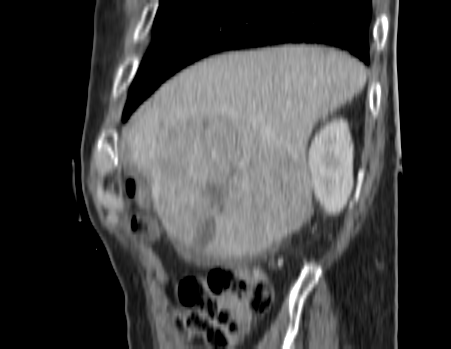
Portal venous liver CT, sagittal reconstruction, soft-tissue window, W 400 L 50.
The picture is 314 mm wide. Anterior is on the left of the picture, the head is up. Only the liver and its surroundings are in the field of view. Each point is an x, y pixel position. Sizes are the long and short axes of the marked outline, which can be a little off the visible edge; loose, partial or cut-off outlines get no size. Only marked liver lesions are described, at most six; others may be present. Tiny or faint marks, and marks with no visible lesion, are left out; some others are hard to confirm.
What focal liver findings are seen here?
There is a large hypoattenuating lesion in the right hepatic lobe.
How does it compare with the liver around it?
Its attenuation is about 85 HU; the adjacent liver is about 110 HU. It enhances unevenly, from about 40 to 100 HU.
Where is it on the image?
Location on the image: (223, 193).